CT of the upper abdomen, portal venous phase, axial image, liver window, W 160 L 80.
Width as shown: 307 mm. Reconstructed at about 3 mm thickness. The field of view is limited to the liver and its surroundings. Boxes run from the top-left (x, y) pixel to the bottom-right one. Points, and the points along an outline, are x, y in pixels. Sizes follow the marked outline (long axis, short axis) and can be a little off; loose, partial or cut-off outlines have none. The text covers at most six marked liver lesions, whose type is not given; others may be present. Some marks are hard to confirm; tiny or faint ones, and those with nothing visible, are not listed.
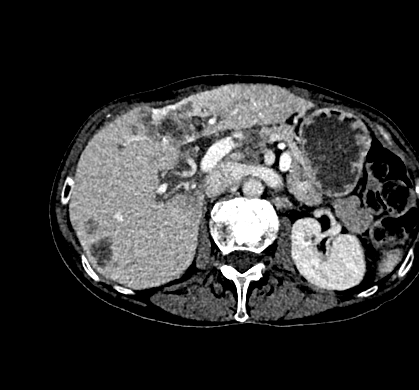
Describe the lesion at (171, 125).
Hypoattenuating, poorly enhancing lesion in the liver. It is hypoattenuating to the liver parenchyma by about 40 HU (55 versus 95 HU). It may consist of adjoining lesions.
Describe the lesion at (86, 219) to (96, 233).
Ovoid hypoattenuating focal lesion in the right liver lobe, about 1.1 x 0.8 cm. It measures about 70 HU against about 100 HU in the liver around it.
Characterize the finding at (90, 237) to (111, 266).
Hypoattenuating, poorly enhancing focal lesion in the right lobe, posteriorly, about 2.2 x 1.6 cm. It measures about 45 HU against about 100 HU in the liver around it.